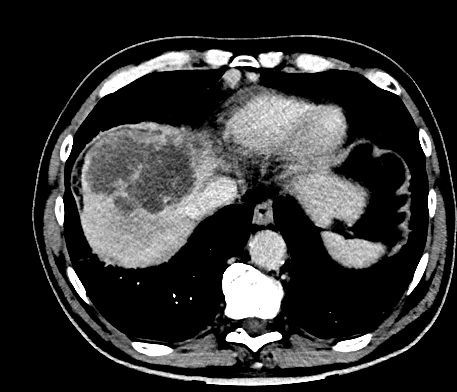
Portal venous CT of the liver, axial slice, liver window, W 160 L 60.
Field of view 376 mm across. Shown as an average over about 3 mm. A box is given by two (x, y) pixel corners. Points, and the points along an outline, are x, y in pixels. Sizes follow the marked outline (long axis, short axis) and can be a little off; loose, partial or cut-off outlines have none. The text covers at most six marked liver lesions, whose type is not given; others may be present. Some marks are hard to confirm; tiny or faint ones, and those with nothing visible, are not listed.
Description: A hypoattenuating, poorly enhancing lesion is seen mostly in the right hepatic lobe; it measures about 102 x 70 mm on this slice. It is hypoattenuating to the liver parenchyma by about 45 HU (40 versus 85 HU). Its outline runs through (117, 131) (149, 132) (165, 141) (174, 134) (201, 137) (205, 149) (194, 167) (195, 179) (190, 191) (158, 212) (136, 207) (127, 214) (119, 210) (111, 195) (93, 191) (86, 178) (89, 167) (88, 152) (96, 141).
IMPRESSION: Hypoattenuating, poorly enhancing lesion mostly in the right hepatic lobe, up to 10.2 cm here.